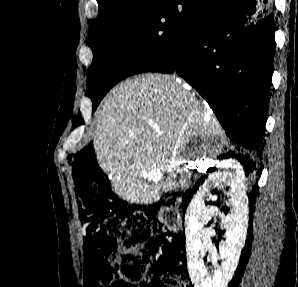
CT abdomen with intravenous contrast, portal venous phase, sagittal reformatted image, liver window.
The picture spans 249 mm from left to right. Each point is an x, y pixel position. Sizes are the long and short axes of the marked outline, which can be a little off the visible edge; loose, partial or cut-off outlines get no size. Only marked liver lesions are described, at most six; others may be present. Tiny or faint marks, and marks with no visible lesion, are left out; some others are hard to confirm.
On this image: An oval hypoattenuating lesion is seen in the right lobe, posteriorly; it measures about 36 x 27 mm on this plane. It is hypoattenuating to the liver parenchyma by about 35 HU (60 versus 95 HU).
Impression: Oval hypoattenuating lesion, 3.6 cm, in the right lobe.